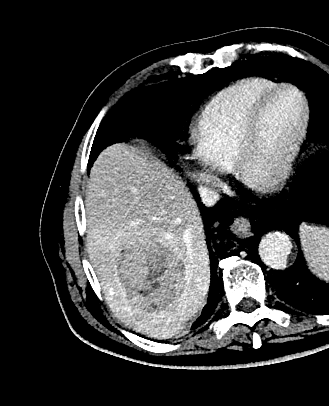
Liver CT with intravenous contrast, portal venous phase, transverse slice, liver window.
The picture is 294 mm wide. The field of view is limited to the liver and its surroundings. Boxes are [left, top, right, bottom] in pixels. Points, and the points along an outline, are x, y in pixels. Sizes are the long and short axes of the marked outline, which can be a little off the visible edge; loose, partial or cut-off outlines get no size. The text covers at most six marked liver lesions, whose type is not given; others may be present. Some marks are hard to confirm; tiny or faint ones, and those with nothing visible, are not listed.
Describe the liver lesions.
A hypoattenuating lesion is seen in the right hepatic lobe; it measures about 7.1 x 5.8 cm on this slice.
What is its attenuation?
It measures about 75 HU against about 95 HU in the liver around it.
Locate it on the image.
Its edge follows 152,237 154,237 157,241 170,247 180,257 184,265 182,285 177,296 175,305 173,309 170,310 164,309 151,312 144,311 133,298 128,296 127,292 118,276 116,261 121,249 125,247 135,246 140,243 144,243.